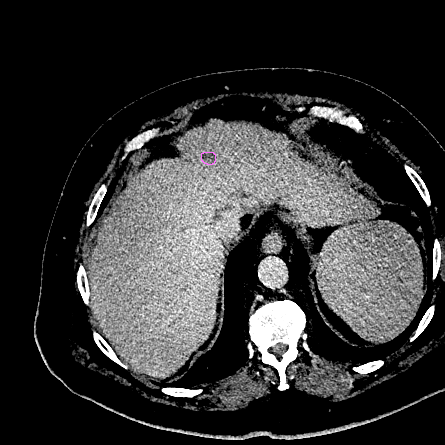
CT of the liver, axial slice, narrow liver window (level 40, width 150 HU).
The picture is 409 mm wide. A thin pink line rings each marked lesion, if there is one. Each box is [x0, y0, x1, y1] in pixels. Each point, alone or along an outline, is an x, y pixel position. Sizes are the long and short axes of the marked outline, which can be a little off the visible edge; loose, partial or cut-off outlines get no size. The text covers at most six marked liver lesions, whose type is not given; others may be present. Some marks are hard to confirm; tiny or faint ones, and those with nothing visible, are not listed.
- Findings: A round lesion is seen in the liver; it measures about 1.3 x 1.1 cm on this slice.
- Impression: Round lesion in the liver, 1.3 cm on this slice.